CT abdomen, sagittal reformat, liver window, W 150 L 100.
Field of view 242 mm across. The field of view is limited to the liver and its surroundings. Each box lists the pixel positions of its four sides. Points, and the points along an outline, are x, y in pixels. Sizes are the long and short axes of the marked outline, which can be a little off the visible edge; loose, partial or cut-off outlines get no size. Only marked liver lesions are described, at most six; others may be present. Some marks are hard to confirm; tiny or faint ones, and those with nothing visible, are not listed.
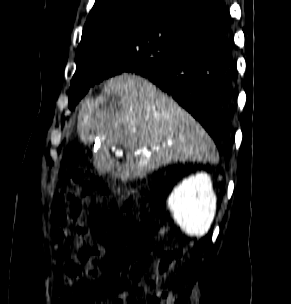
There is a hypoattenuating lesion in the right liver lobe, anteriorly, subcapsular. It measures about 80 HU against about 105 HU in the liver around it. It may consist of adjoining lesions. It lies at (111, 102).